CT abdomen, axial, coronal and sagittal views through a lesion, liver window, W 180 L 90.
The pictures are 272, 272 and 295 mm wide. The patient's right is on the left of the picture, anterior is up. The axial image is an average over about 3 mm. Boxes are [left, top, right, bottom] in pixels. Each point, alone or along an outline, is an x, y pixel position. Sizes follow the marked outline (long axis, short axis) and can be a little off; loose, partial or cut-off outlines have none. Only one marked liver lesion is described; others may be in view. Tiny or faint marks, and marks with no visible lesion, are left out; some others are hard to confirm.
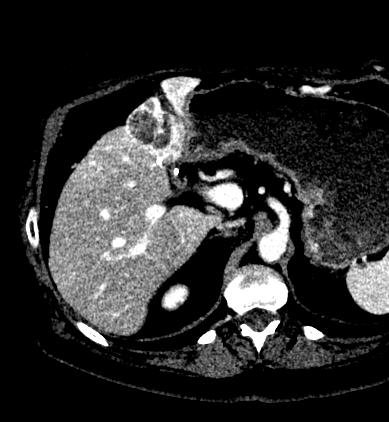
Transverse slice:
Hypoattenuating lesion in the liver, subcapsular, about 33 by 28 mm. It is hypoattenuating to the liver parenchyma by about 55 HU (70 versus 125 HU). It is heterogeneous, ranging from about 40 to 150 HU. Position: [129, 102, 172, 148].
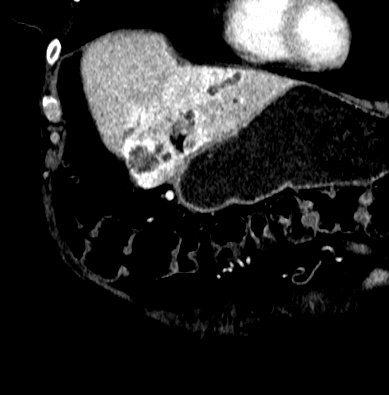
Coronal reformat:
It lies at (144, 158).
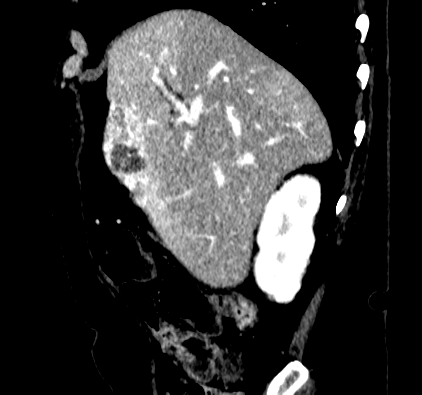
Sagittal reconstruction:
26 by 22 mm. Location on the image: [108, 143, 144, 172].
Impression: Hypoattenuating lesion in the liver.